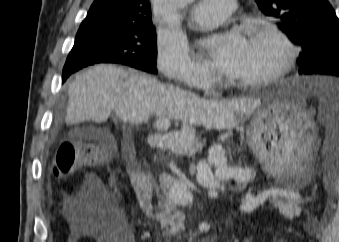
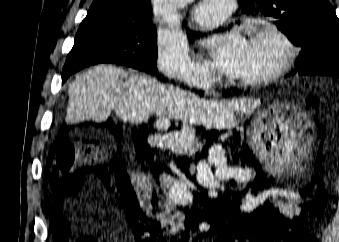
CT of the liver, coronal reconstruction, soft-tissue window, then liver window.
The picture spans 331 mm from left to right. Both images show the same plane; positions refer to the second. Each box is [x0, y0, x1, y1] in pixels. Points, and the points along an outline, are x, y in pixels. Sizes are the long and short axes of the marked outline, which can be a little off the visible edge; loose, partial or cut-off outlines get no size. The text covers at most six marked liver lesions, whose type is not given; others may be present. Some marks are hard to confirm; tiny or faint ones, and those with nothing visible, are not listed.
- Findings: This plane shows a round hypoattenuating focal lesion in the liver, about 12 by 11 mm.
- Appearance: Its attenuation is about 35 HU; the adjacent liver is about 80 HU.
- Position: Its bounding box is [234, 111, 245, 122].
- Impression: Round hypoattenuating focal lesion, 1.2 cm, in the liver.